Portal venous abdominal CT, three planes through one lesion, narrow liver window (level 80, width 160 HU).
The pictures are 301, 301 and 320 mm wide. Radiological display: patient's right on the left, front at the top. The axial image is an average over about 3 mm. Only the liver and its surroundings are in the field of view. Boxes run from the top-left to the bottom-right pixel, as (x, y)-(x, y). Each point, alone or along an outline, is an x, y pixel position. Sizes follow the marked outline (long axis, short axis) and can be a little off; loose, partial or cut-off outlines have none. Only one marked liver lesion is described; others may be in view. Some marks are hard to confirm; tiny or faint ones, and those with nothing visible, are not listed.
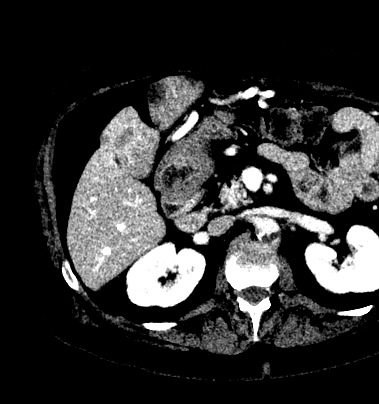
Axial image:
There is a hypoattenuating lesion in the liver, measuring about 13 by 10 mm. It is hypoattenuating to the liver parenchyma by about 75 HU (10 versus 85 HU). Outline: (155, 86) (159, 87) (162, 91) (162, 98) (158, 102) (153, 101) (150, 95) (151, 89).
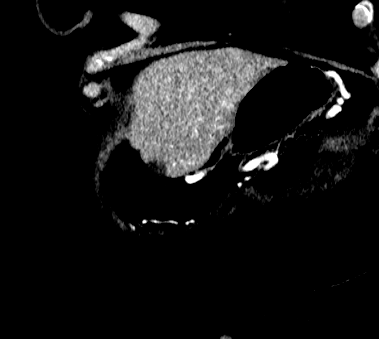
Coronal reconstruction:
Location on the image: (154, 164).
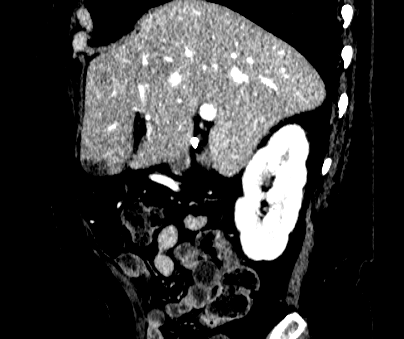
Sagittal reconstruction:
Position: (88, 163).
Summary: Hypoattenuating lesion in the liver.